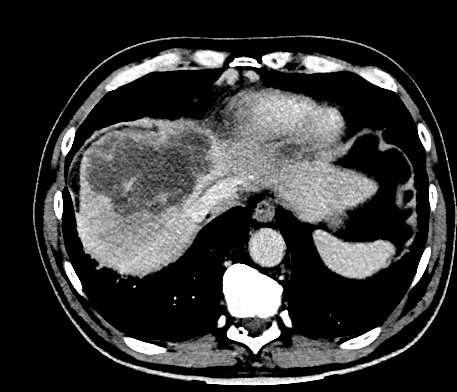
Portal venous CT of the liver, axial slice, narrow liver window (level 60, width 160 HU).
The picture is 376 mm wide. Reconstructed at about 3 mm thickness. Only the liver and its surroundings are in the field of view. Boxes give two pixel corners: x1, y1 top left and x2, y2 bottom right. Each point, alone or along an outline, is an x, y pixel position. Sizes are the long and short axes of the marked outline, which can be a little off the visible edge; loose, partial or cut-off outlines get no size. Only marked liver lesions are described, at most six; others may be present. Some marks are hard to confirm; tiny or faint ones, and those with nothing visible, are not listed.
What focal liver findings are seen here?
Hypoattenuating, poorly enhancing lesion mostly in the right hepatic lobe, about 108 by 72 mm.
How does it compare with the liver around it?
Its attenuation is about 40 HU; the adjacent liver is about 80 HU.
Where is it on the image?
Position: x1=86 y1=125 x2=212 y2=217.